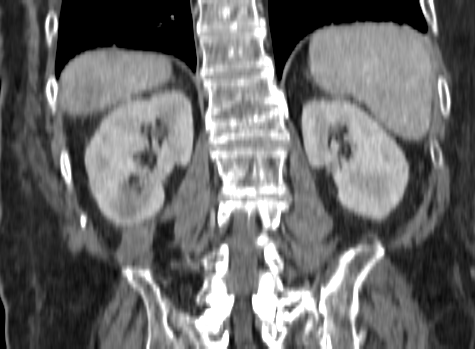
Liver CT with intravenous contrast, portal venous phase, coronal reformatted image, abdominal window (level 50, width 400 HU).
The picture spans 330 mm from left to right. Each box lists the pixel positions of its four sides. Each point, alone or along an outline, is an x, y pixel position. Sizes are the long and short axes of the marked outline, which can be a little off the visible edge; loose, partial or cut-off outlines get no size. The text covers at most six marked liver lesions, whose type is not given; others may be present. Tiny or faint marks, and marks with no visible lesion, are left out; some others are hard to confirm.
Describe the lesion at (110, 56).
Hypoattenuating lesion in the right lobe.
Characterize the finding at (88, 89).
Hypoattenuating lesion in the right lobe, about 2.7 x 2.2 cm. It is hypoattenuating to the liver parenchyma by about 25 HU (70 versus 95 HU).